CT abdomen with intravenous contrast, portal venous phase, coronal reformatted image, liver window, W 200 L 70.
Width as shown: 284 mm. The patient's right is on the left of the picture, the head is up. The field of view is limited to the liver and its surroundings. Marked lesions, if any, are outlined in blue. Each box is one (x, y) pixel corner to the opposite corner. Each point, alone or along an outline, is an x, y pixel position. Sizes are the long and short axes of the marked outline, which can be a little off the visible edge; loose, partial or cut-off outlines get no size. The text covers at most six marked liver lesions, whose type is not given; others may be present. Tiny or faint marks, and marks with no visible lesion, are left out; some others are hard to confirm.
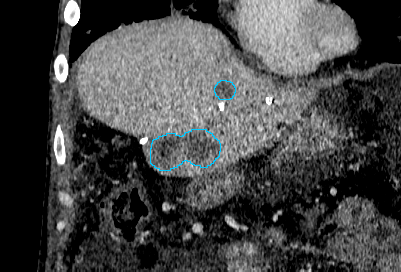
Two marked liver lesions are seen on this plane. (1) 5.0 x 2.7 cm poorly enhancing, hypoattenuating mass in the liver, at (199, 147). (2) Rounded hypoattenuating lesion, 1.4 x 1.3 cm, in the left liver lobe, at (225, 90). Lesion 1 measures about 45 HU against about 80 HU in the liver around it.